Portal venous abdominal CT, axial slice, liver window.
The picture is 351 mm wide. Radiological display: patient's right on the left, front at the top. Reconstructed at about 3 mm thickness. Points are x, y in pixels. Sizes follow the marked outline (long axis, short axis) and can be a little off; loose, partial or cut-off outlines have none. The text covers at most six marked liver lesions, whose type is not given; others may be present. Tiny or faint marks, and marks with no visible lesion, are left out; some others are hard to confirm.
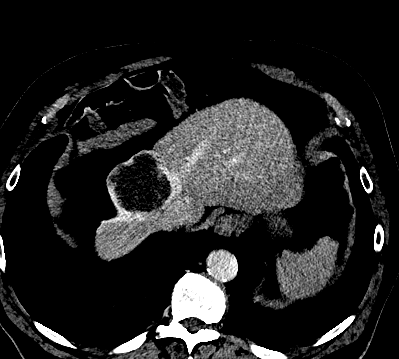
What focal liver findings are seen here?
There is a rounded hypoattenuating lesion in the liver, abutting the liver capsule, measuring about 56 x 51 mm.
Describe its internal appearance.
It is hypoattenuating to the liver parenchyma by about 90 HU (20 versus 110 HU). It is well defined.